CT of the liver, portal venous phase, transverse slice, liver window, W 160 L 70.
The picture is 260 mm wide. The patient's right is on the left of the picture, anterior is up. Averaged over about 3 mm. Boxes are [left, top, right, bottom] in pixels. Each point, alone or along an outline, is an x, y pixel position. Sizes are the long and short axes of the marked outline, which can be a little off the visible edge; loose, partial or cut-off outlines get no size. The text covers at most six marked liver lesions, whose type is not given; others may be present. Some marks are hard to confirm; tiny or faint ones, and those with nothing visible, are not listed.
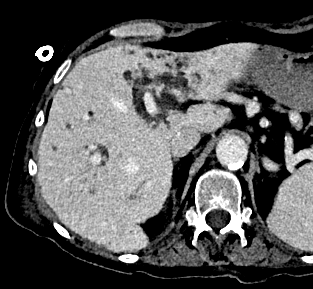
At least three marked liver lesions are seen on this slice. (1) Hypoattenuating focal lesion, 0.5 cm, in the right hepatic lobe, within [66, 123, 70, 128]. (2) Hypoattenuating lesion, 0.4 cm, in the right hepatic lobe, within [52, 146, 56, 150]. (3) 0.3 cm hypoattenuating focal lesion in the right lobe, within [90, 190, 93, 192]. At this size, all are too small to characterize.